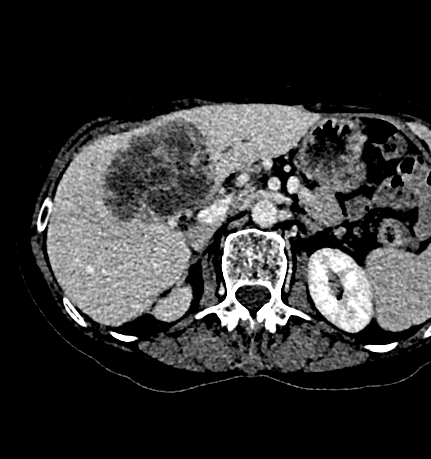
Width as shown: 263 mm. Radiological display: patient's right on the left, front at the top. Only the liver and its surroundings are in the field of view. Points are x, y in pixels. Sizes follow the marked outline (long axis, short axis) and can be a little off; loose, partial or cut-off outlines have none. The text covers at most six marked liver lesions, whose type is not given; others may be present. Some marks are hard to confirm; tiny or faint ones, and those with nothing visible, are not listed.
Portal venous CT of the liver, axial image, liver window.
Findings: Poorly enhancing, hypoattenuating lesion in the liver, about 74 x 61 mm. It measures about 45 HU against about 100 HU in the liver around it.
Summary: Poorly enhancing, hypoattenuating lesion in the liver, 7.4 cm on this slice.